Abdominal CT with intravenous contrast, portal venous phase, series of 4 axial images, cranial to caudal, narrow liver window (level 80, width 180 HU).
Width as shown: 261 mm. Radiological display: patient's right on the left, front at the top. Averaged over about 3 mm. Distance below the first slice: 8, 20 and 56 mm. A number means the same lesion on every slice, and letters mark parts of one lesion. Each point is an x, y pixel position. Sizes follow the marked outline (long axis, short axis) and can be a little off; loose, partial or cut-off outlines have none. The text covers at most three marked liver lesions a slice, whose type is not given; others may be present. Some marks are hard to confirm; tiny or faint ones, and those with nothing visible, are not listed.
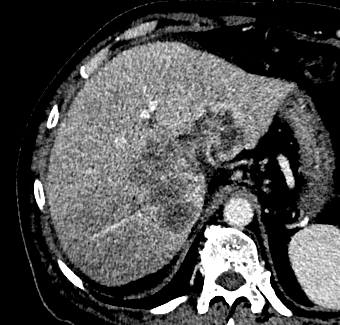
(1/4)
(1) This slice shows a lobulated hypoattenuating lesion in the liver, about 102 x 60 mm overall. Its attenuation is about 60 HU; the adjacent liver is about 95 HU. It enhances only in part, measuring from about 25 to 95 HU.
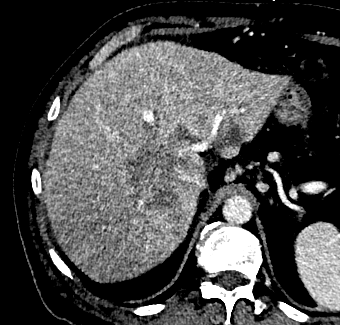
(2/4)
(1) Large hypoattenuating mass lesion in the liver. Its attenuation is about 70 HU; the adjacent liver is about 95 HU. It is partially enhancing, ranging from about 35 to 105 HU. Position: (156, 169).
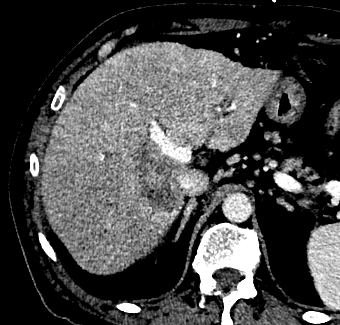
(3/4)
This slice shows two marked areas that join into one lesion outside it. (1a) 56 x 33 mm hypoattenuating part mainly in the right lobe, at (154, 173). (1b) Mildly hypoattenuating part in the left hepatic lobe, at (233, 133). Part 1a is hypoattenuating to the liver parenchyma by about 25 HU (65 versus 90 HU).
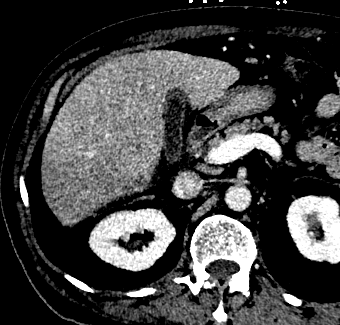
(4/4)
(1) This slice shows a poorly enhancing, hypoattenuating lesion in the right lobe. It is larger on the slices above. It is hypoattenuating to the liver parenchyma by about 35 HU (50 versus 85 HU). Location on the image: (140, 182).
Conclusion: Marked liver lesions in both lobes; areas that are separate on one slice join above or below it.